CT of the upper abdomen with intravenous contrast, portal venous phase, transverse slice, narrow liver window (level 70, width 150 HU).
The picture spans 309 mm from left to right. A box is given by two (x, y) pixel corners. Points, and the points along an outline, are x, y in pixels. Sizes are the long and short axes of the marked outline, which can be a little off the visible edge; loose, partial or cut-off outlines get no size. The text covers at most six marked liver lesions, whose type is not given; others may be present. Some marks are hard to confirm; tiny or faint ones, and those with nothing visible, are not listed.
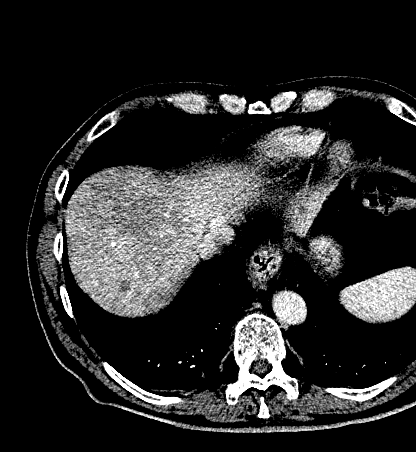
On this image: This slice shows three marked areas, which belong to two liver lesions. (1a) Slightly hypoattenuating part mostly in the right hepatic lobe, at (141, 218). This slice passes near its upper end. (1b) Hypoattenuating part in the right lobe, at (97, 189). This slice passes near its upper end. (2) 8 mm hypoattenuating lesion in the right hepatic lobe, outline (123, 281) (127, 281) (129, 283) (129, 288) (124, 291) (120, 288). Part 1a is hypoattenuating to the liver parenchyma by about 15 HU (70 versus 85 HU).
Summary: Multiple liver lesions in the right lobe. All are hypoattenuating to the liver.